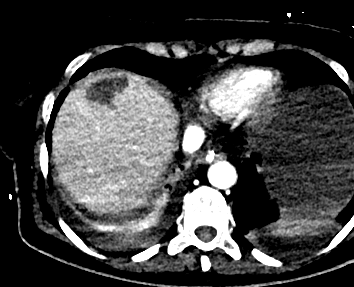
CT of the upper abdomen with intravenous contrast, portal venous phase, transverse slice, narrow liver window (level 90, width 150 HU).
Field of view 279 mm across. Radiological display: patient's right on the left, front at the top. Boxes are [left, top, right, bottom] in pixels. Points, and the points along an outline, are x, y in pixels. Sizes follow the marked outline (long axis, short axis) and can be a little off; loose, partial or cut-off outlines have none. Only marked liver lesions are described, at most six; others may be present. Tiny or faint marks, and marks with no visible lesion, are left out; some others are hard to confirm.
Description: This slice shows a hypoattenuating, poorly enhancing mass lesion mostly in the right hepatic lobe, about 35 by 22 mm. Its attenuation is about 55 HU; the adjacent liver is about 120 HU. It is well circumscribed. Its outline runs through 119,77 126,78 127,85 121,90 116,91 114,93 111,105 100,104 87,98 86,91 93,83 105,78 113,79.
Summary: Hypoattenuating, poorly enhancing mass lesion, 3.5 cm, mostly in the right hepatic lobe.